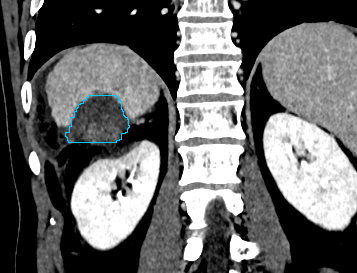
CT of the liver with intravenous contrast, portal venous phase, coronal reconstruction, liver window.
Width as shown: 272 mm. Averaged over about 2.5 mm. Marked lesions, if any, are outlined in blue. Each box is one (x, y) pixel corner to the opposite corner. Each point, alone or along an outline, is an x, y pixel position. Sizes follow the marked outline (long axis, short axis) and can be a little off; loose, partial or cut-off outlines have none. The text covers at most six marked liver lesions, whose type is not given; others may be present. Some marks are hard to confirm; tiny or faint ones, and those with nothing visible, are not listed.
This plane shows a poorly enhancing, hypoattenuating mass in the right liver lobe, subcapsular, about 49 by 39 mm. Its attenuation is about 45 HU; the adjacent liver is about 115 HU.